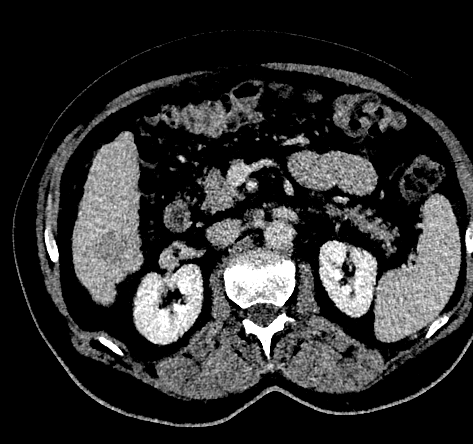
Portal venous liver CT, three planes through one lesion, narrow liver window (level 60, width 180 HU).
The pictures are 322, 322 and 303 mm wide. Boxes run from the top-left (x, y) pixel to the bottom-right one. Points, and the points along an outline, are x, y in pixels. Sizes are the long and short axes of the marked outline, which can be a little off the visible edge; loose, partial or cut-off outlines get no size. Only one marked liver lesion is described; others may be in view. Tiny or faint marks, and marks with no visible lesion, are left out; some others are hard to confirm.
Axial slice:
This slice shows a round hypoattenuating lesion in the right lobe, about 2.4 x 2.2 cm. It measures about 65 HU against about 85 HU in the liver around it. Its edge follows 108,232 123,236 128,240 128,248 126,252 119,261 114,263 101,259 95,252 95,245 100,238.
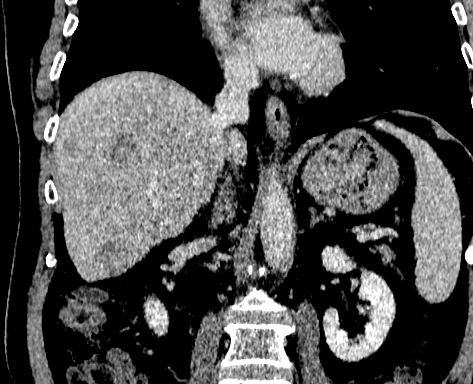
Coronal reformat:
2.4 x 2.3 cm. Its outline runs through 108,241 118,242 128,251 128,263 120,272 107,273 96,263 95,255 98,249 102,244.
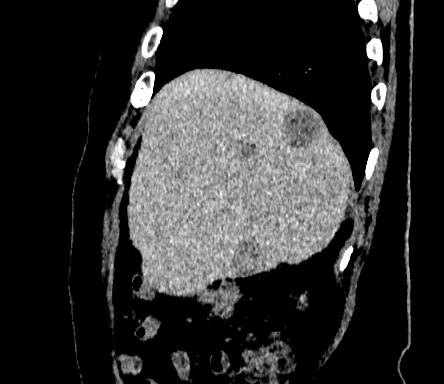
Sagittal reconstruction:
2.3 x 2.2 cm. Outline: 241,241 251,242 252,244 257,245 263,254 262,262 253,272 240,273 232,263 232,258 235,256 237,246.
Conclusion: The lesion has a longest axial diameter of 24 mm over all slices, spans 23 mm from top to bottom and holds about 5.5 mL.